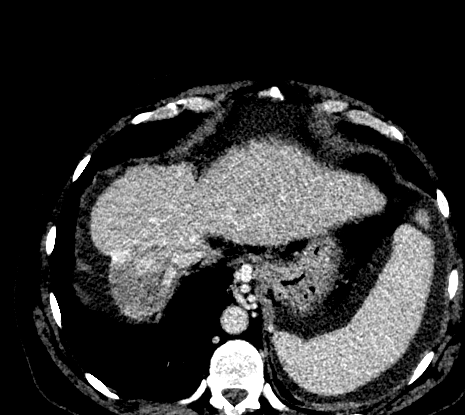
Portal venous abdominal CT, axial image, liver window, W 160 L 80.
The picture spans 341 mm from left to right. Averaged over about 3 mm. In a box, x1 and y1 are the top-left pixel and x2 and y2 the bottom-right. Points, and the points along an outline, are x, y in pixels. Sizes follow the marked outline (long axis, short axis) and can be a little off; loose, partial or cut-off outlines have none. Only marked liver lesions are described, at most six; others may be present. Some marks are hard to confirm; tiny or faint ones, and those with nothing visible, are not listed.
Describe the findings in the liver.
Hypoattenuating mass mainly in the right lobe, about 56 x 44 mm.
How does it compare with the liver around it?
It measures about 80 HU against about 110 HU in the liver around it.
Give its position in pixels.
Position: x1=109 y1=247 x2=168 y2=316.